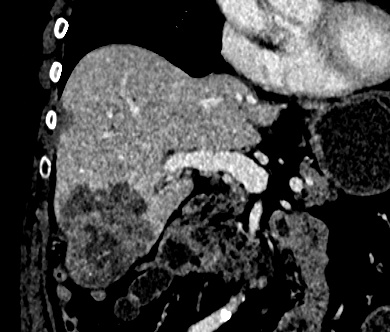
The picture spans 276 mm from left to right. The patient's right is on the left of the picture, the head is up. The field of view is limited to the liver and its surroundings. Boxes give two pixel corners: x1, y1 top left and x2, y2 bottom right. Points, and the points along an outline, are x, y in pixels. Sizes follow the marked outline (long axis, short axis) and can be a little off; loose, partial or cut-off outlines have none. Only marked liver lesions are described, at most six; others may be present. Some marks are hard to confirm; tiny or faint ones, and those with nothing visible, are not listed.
Portal venous liver CT, coronal reformat, liver window.
Findings: Hypoattenuating lesion in the right liver lobe, subcapsular, about 78 by 73 mm. It measures about 65 HU against about 110 HU in the liver around it. It shows heterogeneous contrast enhancement, from about 40 to 90 HU. Outline: 118,181 127,182 145,202 147,207 141,218 151,226 154,238 147,251 136,256 118,278 98,285 87,285 73,275 68,265 70,245 67,233 59,221 58,202 77,185 86,185 94,191 106,187 110,182.
Impression: Hypoattenuating lesion in the right liver lobe, up to 7.8 cm here.